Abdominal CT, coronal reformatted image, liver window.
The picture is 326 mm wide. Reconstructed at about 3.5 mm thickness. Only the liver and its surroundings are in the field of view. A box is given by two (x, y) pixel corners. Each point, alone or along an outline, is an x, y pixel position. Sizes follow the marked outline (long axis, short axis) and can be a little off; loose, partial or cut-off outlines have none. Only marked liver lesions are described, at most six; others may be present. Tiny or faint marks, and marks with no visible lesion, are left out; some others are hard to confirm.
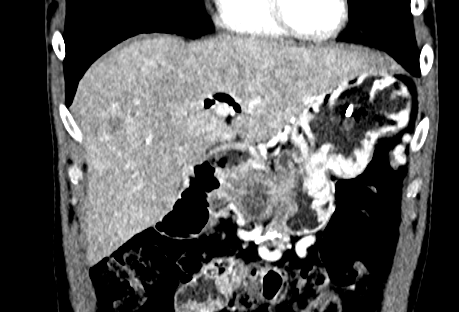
Findings: There is a hypoattenuating focal lesion in the right hepatic lobe. It measures about 75 HU against about 95 HU in the liver around it. Location on the image: (115, 125).
Impression: Hypoattenuating focal lesion in the right hepatic lobe on this plane.